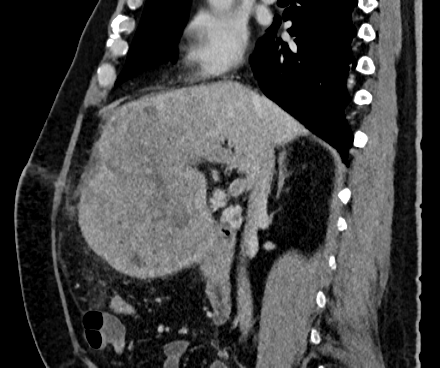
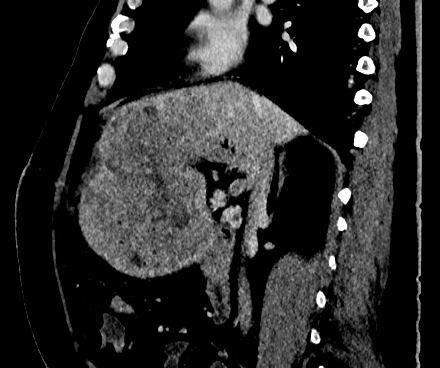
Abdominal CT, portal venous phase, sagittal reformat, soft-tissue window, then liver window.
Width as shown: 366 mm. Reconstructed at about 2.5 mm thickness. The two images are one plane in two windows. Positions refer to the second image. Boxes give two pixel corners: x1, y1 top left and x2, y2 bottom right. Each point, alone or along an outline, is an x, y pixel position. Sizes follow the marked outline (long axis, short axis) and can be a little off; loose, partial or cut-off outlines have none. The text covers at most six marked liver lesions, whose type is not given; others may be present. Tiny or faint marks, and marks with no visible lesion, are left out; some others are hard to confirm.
Findings: This plane shows a large lobulated hypoattenuating mass mainly in the left lobe, subcapsular. It measures about 65 HU against about 95 HU in the liver around it. Its outline is notched, as when neighboring lesions touch. Location on the image: (141, 214).
Conclusion: Large lobulated hypoattenuating mass mainly in the left lobe on this plane.